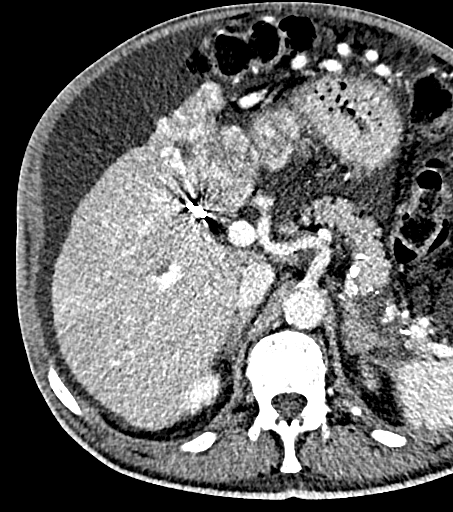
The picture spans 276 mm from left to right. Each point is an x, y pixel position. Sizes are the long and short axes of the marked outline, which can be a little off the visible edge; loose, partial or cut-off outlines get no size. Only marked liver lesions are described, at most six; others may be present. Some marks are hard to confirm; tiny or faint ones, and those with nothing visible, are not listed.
CT abdomen, portal venous phase, axial slice, narrow liver window (level 50, width 150 HU).
There is a hyperattenuating focal lesion in the left hepatic lobe. This slice passes near its lower end. It measures about 90 HU against about 70 HU in the liver around it. It lies at (209, 92).